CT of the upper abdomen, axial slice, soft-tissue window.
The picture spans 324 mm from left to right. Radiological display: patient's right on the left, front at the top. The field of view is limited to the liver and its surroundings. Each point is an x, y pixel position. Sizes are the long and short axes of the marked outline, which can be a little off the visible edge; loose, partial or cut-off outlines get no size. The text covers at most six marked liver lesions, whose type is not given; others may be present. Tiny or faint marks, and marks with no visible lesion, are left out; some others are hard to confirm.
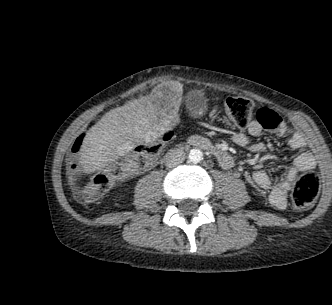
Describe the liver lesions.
A hypoattenuating lesion is seen in the liver; it measures about 38 by 30 mm on this slice.
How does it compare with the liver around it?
It measures about 50 HU against about 75 HU in the liver around it.